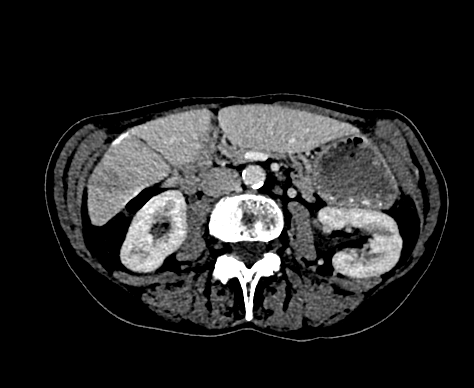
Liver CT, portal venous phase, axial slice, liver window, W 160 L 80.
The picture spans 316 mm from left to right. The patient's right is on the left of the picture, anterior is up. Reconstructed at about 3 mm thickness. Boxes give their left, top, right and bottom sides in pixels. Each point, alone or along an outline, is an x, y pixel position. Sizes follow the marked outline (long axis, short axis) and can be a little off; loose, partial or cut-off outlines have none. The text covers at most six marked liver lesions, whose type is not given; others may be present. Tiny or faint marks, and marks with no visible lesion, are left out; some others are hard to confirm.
Findings: There is a mildly hypoattenuating lesion in the right lobe. This slice passes near its lower end. It is hypoattenuating to the liver parenchyma by about 15 HU (80 versus 95 HU). Location on the image: (107, 179).
Summary: Mildly hypoattenuating lesion in the right lobe.